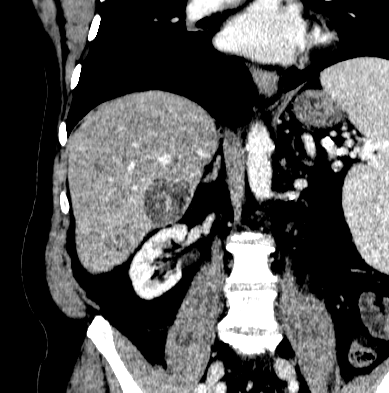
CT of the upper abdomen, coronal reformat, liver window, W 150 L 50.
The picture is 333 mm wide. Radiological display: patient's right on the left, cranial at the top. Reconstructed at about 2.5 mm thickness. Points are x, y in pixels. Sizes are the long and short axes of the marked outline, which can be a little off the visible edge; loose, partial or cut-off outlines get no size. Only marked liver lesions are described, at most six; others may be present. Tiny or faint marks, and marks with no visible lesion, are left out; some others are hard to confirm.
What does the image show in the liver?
There is a hypoattenuating lesion in the right liver lobe, subcapsular, measuring about 45 by 37 mm.
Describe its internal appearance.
It is hypoattenuating to the liver parenchyma by about 35 HU (35 versus 70 HU).